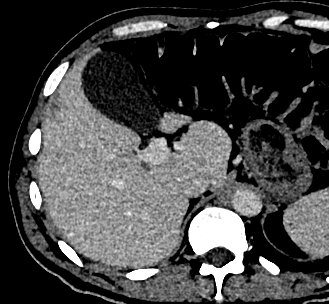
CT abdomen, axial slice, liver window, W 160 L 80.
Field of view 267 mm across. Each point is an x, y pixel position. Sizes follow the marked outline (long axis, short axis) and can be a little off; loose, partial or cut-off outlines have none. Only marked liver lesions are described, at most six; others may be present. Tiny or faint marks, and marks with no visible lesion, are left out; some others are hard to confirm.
This slice shows a hypoattenuating focal lesion in the right lobe. This slice passes near its lower end. Location on the image: (54, 107).